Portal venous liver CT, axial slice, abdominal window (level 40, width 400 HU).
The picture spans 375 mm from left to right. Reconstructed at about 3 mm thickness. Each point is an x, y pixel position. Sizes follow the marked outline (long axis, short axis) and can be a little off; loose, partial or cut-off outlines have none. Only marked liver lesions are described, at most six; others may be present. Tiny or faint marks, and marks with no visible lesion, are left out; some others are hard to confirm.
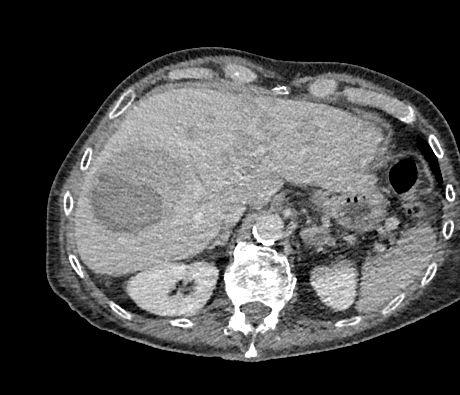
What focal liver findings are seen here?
There are at least four marked areas on this slice; they are parts of at least three liver lesions. (1) Hypoattenuating mass, 8.6 x 6.6 cm, mainly in the right lobe, at (124, 197). (2a) Part with heterogeneous contrast enhancement, in the left liver lobe, at (256, 127). (3) 0.9 cm hypoattenuating lesion in the liver, at (192, 133). (2b) 0.6 cm hypoattenuating part in the left hepatic lobe, at (305, 119).
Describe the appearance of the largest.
Lesion 1 measures about 70 HU against about 110 HU in the liver around it.